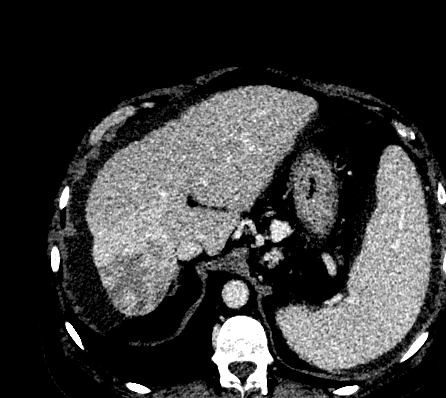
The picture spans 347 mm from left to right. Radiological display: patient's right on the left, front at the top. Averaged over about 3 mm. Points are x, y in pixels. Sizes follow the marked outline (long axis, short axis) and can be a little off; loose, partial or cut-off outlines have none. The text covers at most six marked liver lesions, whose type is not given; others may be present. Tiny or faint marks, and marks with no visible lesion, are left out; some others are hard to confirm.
Abdominal CT, portal venous phase, axial slice, liver window, W 160 L 90.
{"findings": "Hypoattenuating lesion in the right liver lobe, toward the back, about 58 x 51 mm.", "appearance": "Its attenuation is about 95 HU; the adjacent liver is about 120 HU.", "impression": "Hypoattenuating lesion in the right liver lobe, up to 5.8 cm here."}